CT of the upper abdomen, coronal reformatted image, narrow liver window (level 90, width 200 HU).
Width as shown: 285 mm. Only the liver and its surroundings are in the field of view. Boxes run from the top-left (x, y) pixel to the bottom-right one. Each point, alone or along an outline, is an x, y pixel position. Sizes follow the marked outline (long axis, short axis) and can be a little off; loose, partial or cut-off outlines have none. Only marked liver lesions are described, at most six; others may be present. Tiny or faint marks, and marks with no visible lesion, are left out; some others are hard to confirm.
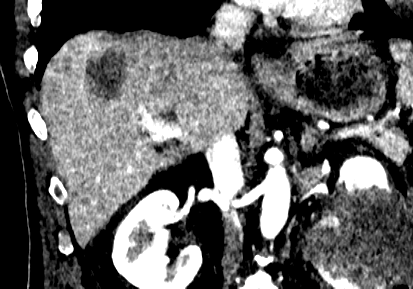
Two marked liver lesions are seen on this plane. (1) 37 x 28 mm hypoattenuating mass lesion in the right lobe, within (86, 49) to (125, 101). (2) 12 x 9 mm hypoattenuating lesion in the right lobe, within (161, 109) to (176, 121). Lesion 1's attenuation is about 45 HU; the adjacent liver is about 115 HU.